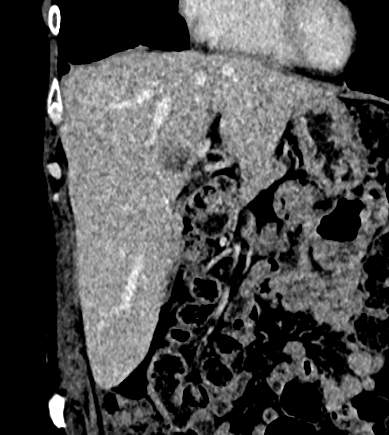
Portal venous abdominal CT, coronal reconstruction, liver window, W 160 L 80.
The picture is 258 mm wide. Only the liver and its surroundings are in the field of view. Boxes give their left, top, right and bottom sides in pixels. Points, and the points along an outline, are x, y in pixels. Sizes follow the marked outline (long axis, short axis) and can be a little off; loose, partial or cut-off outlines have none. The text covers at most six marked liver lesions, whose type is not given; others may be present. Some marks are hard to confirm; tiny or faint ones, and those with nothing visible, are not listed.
Findings: Rounded hypoattenuating lesion in the liver, about 23 x 20 mm. It measures about 65 HU against about 95 HU in the liver around it. Its bounding box is left=156, top=143, right=190, bottom=172.
IMPRESSION: Rounded hypoattenuating lesion, 2.3 cm, in the liver.